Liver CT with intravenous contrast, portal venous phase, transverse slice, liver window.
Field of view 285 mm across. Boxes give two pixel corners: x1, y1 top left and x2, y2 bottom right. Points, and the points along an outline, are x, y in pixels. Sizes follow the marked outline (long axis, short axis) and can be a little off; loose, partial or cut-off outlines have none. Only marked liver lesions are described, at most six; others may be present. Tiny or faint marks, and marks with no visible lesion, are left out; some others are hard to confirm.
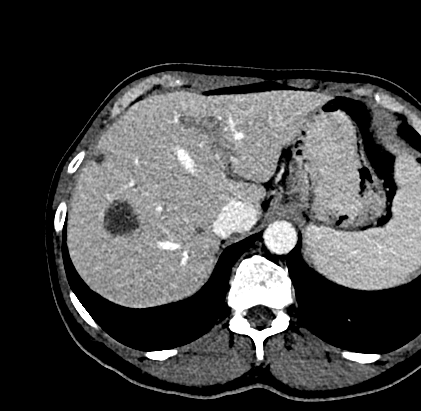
This slice shows at least three marked liver lesions. (1) 2.5 x 2.4 cm round hypoattenuating, poorly enhancing focal lesion in the right lobe, within x1=104 y1=202 x2=139 y2=235. (2) Hypoattenuating focal lesion in the liver, at (209, 124). (3) Hypoattenuating lesion, 0.8 cm, in the right hepatic lobe, toward the front, within x1=93 y1=153 x2=104 y2=163. At this size, lesion 3 is too small to characterize. Lesion 1 measures about 40 HU against about 110 HU in the liver around it.